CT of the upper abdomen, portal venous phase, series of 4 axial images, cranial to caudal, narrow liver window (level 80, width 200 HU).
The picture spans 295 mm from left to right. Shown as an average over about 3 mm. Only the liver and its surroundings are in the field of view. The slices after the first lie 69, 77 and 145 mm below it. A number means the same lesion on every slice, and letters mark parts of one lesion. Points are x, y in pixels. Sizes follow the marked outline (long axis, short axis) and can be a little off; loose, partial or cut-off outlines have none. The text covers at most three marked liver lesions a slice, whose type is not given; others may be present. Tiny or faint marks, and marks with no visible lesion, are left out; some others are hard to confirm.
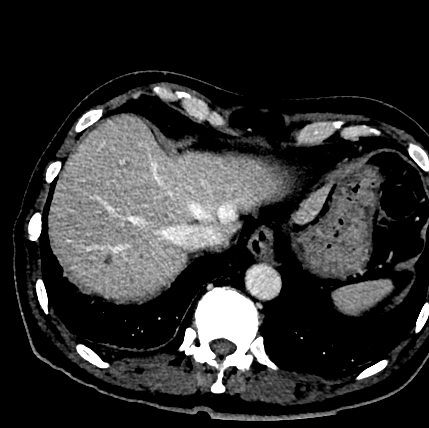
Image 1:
(1) This slice shows a hypoattenuating focal lesion in the right lobe, about 0.6 cm. It is too small to characterize. Location on the image: (108, 259).
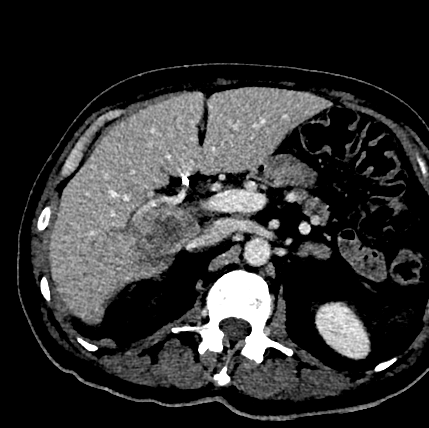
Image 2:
(2) There is a hypoattenuating lesion mostly in the right hepatic lobe, measuring about 5.2 x 3.8 cm. Its attenuation is about 60 HU; the adjacent liver is about 90 HU. It is partially enhancing, ranging from about 35 to 90 HU.
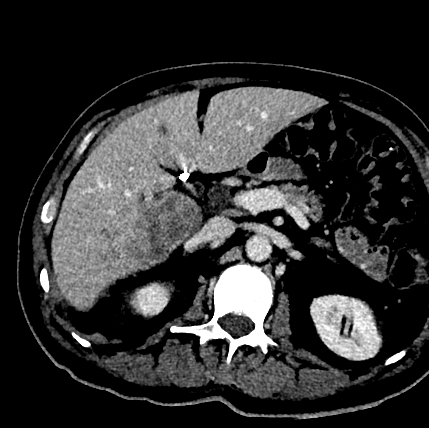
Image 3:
Two marked liver lesions are seen on this slice. (2) Poorly enhancing, hypoattenuating lesion, 5.8 x 3.7 cm, mostly in the right hepatic lobe, abutting the liver capsule, at (164, 223). (3) Hypoattenuating lesion, 0.7 cm, in the liver, at (162, 129). At this size, lesion 3 is too small to characterize. Lesion 2's attenuation is about 60 HU; the adjacent liver is about 95 HU.
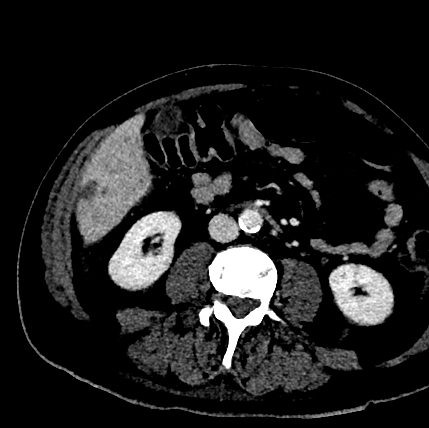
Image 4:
This slice shows two marked liver lesions. (4) Oval hypoattenuating lesion, 1.5 x 1.1 cm, in the right lobe, at (87, 192). (5) Hypoattenuating lesion, 0.3 cm, in the right liver lobe, at (104, 191). At this size, lesion 5 is too small to characterize. Lesion 4 is hypoattenuating to the liver parenchyma by about 55 HU (35 versus 90 HU). It is well defined.
Impression: Five marked liver lesions are seen on these slices. The largest spans 54 mm transverse, 61 mm anteroposterior and 89 mm craniocaudal, volume about 88 mL.